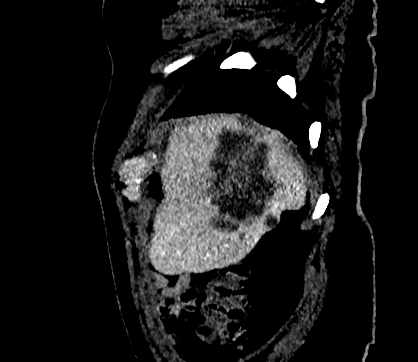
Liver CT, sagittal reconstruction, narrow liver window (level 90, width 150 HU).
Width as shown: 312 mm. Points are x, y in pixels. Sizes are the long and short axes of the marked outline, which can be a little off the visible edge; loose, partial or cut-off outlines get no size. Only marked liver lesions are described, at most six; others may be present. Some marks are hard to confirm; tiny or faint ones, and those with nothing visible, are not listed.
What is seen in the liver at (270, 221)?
Rounded hypoattenuating focal lesion in the right liver lobe, posteriorly, abutting the liver capsule, about 1.1 x 1.0 cm. Its attenuation is about 30 HU; the adjacent liver is about 110 HU.
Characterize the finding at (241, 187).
Hypoattenuating mass lesion in the right hepatic lobe, about 7.8 x 5.5 cm. It measures about 40 HU against about 100 HU in the liver around it.